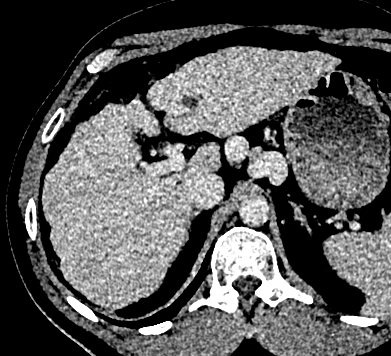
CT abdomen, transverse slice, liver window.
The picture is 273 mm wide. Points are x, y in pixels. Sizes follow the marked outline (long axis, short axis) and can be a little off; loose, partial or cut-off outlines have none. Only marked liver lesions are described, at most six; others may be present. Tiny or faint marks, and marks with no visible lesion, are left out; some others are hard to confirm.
- Findings: Hypoattenuating lesion in the liver, about 12 x 9 mm.
- Appearance: Its attenuation is about 35 HU; the adjacent liver is about 100 HU. It is well circumscribed.
- Position: (189, 103).
- Impression: Hypoattenuating lesion in the liver, 1.2 cm on this slice.